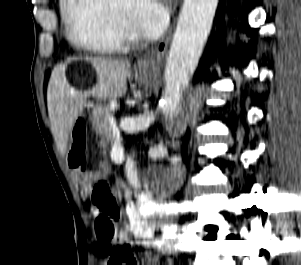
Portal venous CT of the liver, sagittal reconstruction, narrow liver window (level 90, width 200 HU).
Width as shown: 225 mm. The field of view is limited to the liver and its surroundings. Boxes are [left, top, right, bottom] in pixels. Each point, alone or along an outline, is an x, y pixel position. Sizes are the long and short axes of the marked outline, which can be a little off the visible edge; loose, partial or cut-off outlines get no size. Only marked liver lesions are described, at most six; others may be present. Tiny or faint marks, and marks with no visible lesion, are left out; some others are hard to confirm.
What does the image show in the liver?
There is a round hypoattenuating focal lesion in the left hepatic lobe, measuring about 26 by 22 mm.
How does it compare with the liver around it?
It measures about 10 HU against about 110 HU in the liver around it. It is well circumscribed.
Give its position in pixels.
Location on the image: [66, 60, 96, 89].